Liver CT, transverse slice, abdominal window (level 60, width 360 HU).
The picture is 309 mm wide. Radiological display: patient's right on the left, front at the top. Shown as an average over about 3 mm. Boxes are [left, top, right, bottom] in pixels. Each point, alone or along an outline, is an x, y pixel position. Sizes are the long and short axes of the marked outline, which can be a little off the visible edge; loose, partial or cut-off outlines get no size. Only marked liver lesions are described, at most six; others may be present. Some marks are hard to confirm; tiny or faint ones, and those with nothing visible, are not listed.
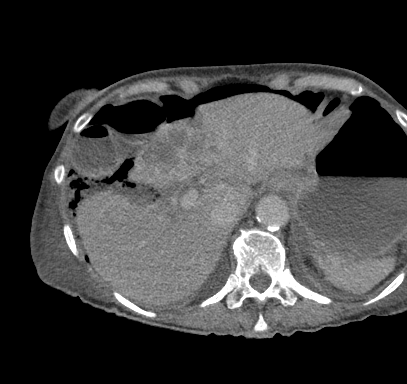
This slice shows two marked liver lesions. (1) Hypoattenuating mass in the liver, at (164, 150). (2) Hypoattenuating lesion in the liver, at (195, 124). Lesion 1 is hypoattenuating to the liver parenchyma by about 25 HU (45 versus 70 HU).